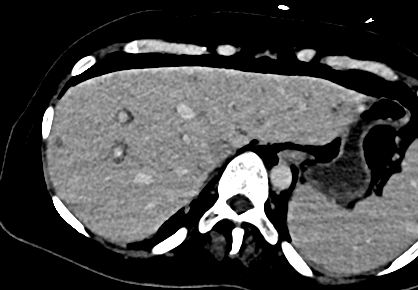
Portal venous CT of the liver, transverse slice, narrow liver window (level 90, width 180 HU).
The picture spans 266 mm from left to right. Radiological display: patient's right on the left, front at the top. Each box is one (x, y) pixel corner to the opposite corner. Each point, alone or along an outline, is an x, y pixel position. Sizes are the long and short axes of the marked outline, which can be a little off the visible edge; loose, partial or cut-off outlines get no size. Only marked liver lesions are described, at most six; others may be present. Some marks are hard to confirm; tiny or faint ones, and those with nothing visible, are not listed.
Description: Hypoattenuating lesion in the right hepatic lobe. This slice passes near its upper end. Location on the image: (59, 143).
Impression: Hypoattenuating lesion in the right hepatic lobe on this slice.